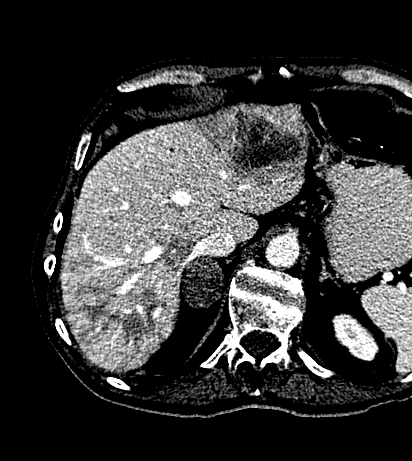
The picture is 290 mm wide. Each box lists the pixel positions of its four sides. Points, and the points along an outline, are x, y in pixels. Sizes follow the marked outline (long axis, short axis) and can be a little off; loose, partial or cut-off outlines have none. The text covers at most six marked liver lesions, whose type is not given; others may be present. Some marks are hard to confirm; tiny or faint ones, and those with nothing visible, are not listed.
CT of the upper abdomen, portal venous phase, axial image, liver window, W 150 L 100.
FINDINGS: A hypoattenuating lesion is seen in the left lobe; it measures about 5.4 x 4.3 cm on this slice. It is hypoattenuating to the liver parenchyma by about 55 HU (50 versus 105 HU). It enhances only in part. Position: left=231, top=112, right=303, bottom=175.
Impression: Hypoattenuating lesion in the left lobe, 5.4 cm on this slice.